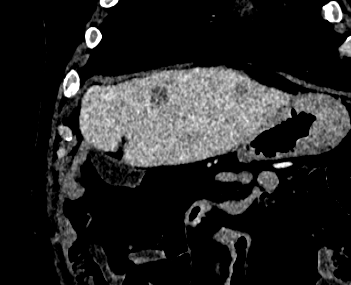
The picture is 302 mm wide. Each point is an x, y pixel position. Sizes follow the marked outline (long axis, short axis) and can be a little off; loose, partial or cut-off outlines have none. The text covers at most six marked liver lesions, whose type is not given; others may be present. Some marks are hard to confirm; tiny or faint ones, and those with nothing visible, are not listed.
CT of the upper abdomen, coronal reformatted image, liver window, W 160 L 90.
{"findings": "This plane shows two marked liver lesions. (1) Round hypoattenuating lesion, 18 by 16 mm, in the left hepatic lobe, at (159, 96). (2) 12 by 12 mm round hypoattenuating focal lesion in the left lobe, at (240, 89).", "appearance": "Lesion 1's attenuation is about 70 HU; the adjacent liver is about 105 HU.", "impression": "Two liver lesions in the left lobe, the largest 1.8 cm on this plane."}